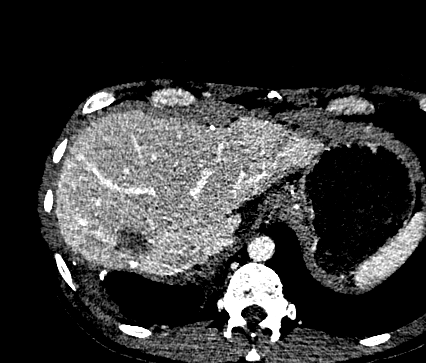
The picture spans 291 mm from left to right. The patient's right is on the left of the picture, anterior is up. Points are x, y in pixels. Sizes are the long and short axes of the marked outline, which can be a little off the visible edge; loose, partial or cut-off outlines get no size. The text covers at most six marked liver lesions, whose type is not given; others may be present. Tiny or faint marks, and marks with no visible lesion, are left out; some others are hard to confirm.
Portal venous CT of the liver, axial slice, liver window.
{"findings": "Ovoid hypoattenuating focal lesion in the right lobe, posteriorly, about 2.4 x 1.8 cm.", "appearance": "Its attenuation is about 65 HU; the adjacent liver is about 115 HU.", "impression": "Ovoid hypoattenuating focal lesion, 2.4 cm, in the right lobe."}